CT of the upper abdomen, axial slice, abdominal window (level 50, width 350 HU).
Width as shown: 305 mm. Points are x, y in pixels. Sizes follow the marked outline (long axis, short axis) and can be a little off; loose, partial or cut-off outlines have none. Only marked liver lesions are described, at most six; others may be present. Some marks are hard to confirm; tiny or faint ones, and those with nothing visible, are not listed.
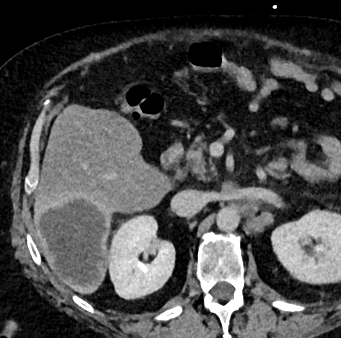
There is a hypoattenuating focal lesion in the right lobe, measuring about 78 x 59 mm. It measures about 20 HU against about 70 HU in the liver around it.